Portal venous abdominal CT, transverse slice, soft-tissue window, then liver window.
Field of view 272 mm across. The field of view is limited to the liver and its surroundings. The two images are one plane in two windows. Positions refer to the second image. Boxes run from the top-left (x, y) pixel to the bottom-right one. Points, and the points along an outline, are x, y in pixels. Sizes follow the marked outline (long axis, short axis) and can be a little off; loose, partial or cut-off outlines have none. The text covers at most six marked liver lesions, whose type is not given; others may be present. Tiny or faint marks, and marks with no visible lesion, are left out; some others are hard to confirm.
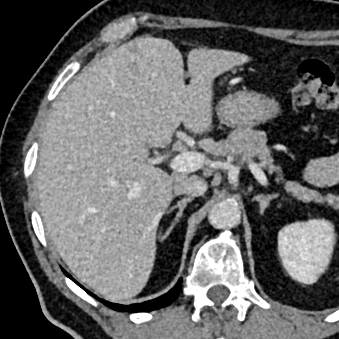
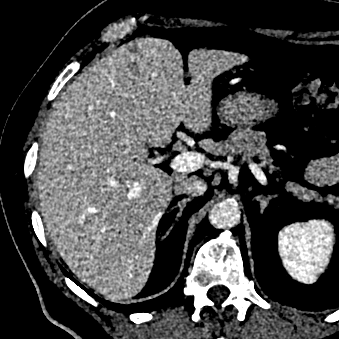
A hypoattenuating focal lesion is seen in the liver. This slice passes near its upper end. It lies at (134, 48).